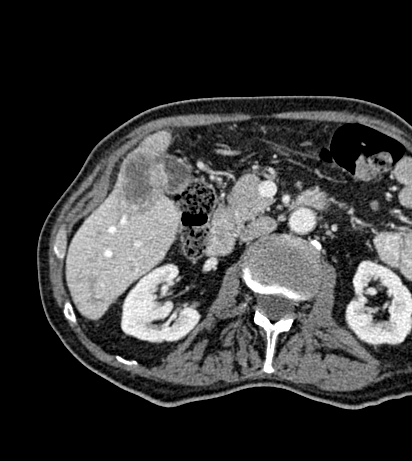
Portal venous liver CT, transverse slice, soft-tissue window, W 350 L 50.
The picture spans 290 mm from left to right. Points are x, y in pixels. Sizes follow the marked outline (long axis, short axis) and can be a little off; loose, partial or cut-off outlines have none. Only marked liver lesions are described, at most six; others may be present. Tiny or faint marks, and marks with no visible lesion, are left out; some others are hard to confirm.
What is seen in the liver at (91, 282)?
Hypoattenuating focal lesion in the right lobe. It is larger on the slices above.
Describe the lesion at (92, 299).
Hypoattenuating lesion in the right lobe, toward the back. It is larger on the slices above. It is hypoattenuating to the liver parenchyma by about 25 HU (95 versus 120 HU).
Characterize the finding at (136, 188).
Ovoid hypoattenuating mass in the right liver lobe, about 4.2 x 2.6 cm. It is hypoattenuating to the liver parenchyma by about 75 HU (45 versus 120 HU). It is partially enhancing, ranging from about 20 to 95 HU.